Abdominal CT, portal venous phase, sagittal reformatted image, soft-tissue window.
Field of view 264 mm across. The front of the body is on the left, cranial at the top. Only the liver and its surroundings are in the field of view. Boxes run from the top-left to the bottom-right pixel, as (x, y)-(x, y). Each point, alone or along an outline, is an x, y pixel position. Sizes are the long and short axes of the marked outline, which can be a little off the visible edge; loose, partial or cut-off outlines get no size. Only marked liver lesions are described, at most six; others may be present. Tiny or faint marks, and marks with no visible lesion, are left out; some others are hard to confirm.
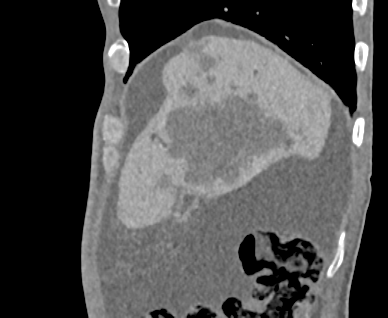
On this image: There are five marked areas on this plane; they are parts of four liver lesions. (1) 87 by 64 mm poorly enhancing, hypoattenuating mass lesion in the right hepatic lobe, outline (249, 93) (256, 96) (266, 115) (282, 122) (291, 138) (290, 145) (273, 148) (260, 156) (252, 170) (233, 183) (217, 184) (210, 189) (184, 183) (181, 166) (165, 148) (165, 122) (169, 113) (203, 97) (218, 100) (231, 94) (242, 96). (2a) Lobulated hypoattenuating, poorly enhancing part in the right lobe, at (197, 48). This plane passes near its edge. (3) Rounded hypoattenuating, poorly enhancing focal lesion, 12 by 10 mm, in the right hepatic lobe, outline (162, 175) (168, 175) (174, 186) (170, 189) (163, 189) (160, 187) (158, 181). (4) Rounded hypoattenuating focal lesion, 10 by 9 mm, in the right hepatic lobe, outline (187, 84) (190, 84) (195, 88) (195, 93) (192, 98) (185, 95) (182, 90) (182, 88). (2b) Hypoattenuating part, in the right liver lobe, at (209, 79). Only its margin lies in this plane. Lesion 1 is hypoattenuating to the liver parenchyma by about 55 HU (40 versus 95 HU).
Conclusion: Multiple liver lesions in the right lobe, up to 8.7 cm here. All are hypoattenuating to the liver.